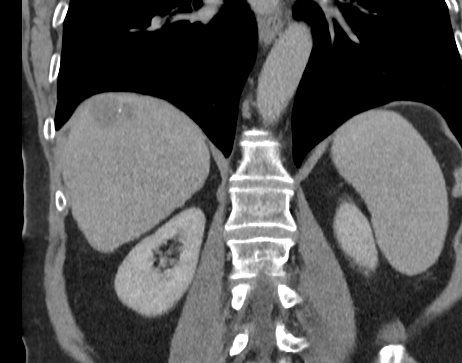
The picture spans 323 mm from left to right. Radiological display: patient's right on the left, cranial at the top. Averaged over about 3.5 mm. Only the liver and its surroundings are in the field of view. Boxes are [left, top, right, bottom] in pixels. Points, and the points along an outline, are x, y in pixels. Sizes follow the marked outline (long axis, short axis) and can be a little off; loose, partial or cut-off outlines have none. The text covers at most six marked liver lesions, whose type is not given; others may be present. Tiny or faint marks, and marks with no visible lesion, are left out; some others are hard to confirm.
Liver CT, coronal reconstruction, soft-tissue window, W 400 L 50.
There is a hypoattenuating lesion in the right liver lobe, abutting the liver capsule, measuring about 31 x 25 mm. It is hypoattenuating to the liver parenchyma by about 25 HU (60 versus 85 HU). Outline: 102,94 112,94 121,102 132,104 133,115 131,118 121,119 114,125 107,126 106,128 98,125 92,115 90,106 94,97 101,96.